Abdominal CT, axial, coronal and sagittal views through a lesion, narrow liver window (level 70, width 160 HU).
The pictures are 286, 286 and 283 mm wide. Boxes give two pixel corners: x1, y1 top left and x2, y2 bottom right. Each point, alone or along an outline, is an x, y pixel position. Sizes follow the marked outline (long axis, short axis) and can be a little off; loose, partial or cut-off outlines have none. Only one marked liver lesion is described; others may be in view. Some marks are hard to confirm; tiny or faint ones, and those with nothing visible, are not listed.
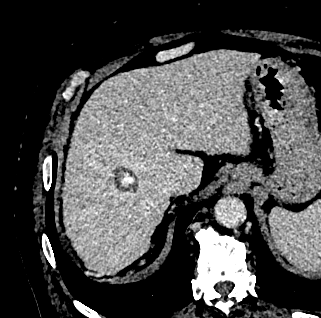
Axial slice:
This slice shows a heterogeneous focal lesion in the right liver lobe, about 26 x 19 mm. Outline: 118,167 122,167 131,171 137,183 137,187 134,191 121,190 116,186 114,181 114,171.
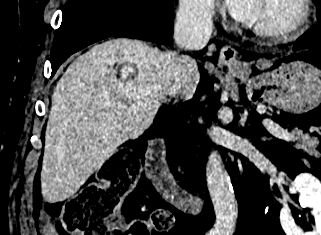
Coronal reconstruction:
21 x 17 mm. Its edge follows 125,62 132,63 137,68 137,74 132,79 122,80 118,79 115,75 115,66 117,64.
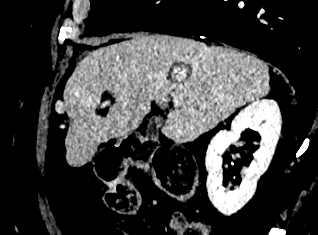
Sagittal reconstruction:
25 x 17 mm. Outline: 176,63 190,64 191,71 188,78 182,81 173,82 167,79 167,74 170,68.
Summary: The lesion has a longest axial diameter of 27 mm over all slices, spans 19 mm from top to bottom and holds about 4.5 mL.